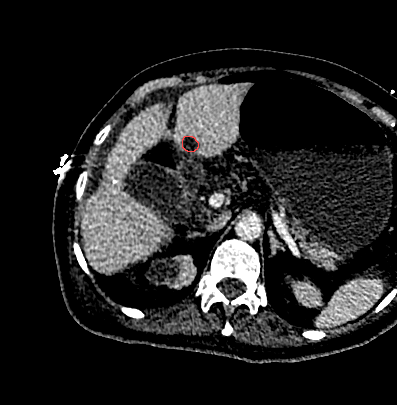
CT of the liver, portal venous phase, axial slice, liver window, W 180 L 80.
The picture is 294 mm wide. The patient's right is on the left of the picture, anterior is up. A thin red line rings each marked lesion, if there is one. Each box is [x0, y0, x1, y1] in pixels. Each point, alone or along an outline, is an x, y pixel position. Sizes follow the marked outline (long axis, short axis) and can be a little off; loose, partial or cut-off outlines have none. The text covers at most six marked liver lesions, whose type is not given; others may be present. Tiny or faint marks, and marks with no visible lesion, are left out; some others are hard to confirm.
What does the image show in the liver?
Rounded hypoattenuating focal lesion in the liver, about 12 by 10 mm.
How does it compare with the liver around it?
Its attenuation is about 5 HU; the adjacent liver is about 95 HU. It is well circumscribed.